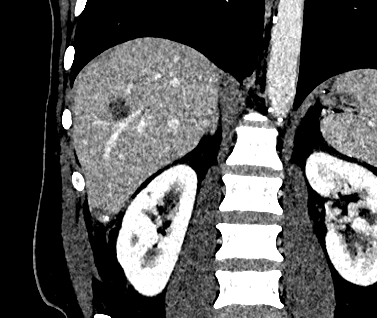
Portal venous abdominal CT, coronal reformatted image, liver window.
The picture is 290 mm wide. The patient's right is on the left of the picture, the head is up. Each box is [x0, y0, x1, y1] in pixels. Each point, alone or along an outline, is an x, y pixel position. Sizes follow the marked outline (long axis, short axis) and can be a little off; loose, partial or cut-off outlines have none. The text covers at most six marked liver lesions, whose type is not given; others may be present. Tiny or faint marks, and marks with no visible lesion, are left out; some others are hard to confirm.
{"findings": "Two marked liver lesions are seen on this plane. (1) Round poorly enhancing, hypoattenuating lesion, 1.8 x 1.7 cm, in the right liver lobe, within [109, 97, 130, 119]. (2) 1.4 x 1.1 cm oval hypoattenuating focal lesion in the right hepatic lobe, abutting the liver capsule, within [92, 209, 109, 222].", "appearance": "Lesion 1 is hypoattenuating to the liver parenchyma by about 65 HU (55 versus 120 HU). It is well defined.", "impression": "Multiple liver lesions in the right lobe, up to 1.8 cm here."}